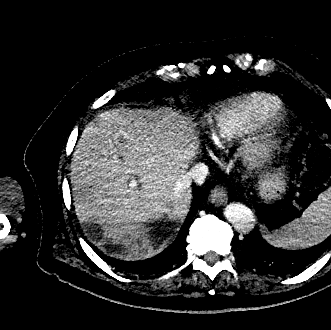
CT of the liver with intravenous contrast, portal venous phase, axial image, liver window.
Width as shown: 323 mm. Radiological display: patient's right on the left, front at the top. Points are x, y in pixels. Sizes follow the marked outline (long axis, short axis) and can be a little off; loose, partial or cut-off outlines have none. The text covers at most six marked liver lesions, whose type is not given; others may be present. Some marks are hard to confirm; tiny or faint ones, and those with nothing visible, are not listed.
Large hypoattenuating mass mostly in the right hepatic lobe, subcapsular. Its attenuation is about 30 HU; the adjacent liver is about 80 HU. It enhances only in part, measuring from about -5 to 65 HU. It may consist of adjoining lesions. Location on the image: (156, 233).